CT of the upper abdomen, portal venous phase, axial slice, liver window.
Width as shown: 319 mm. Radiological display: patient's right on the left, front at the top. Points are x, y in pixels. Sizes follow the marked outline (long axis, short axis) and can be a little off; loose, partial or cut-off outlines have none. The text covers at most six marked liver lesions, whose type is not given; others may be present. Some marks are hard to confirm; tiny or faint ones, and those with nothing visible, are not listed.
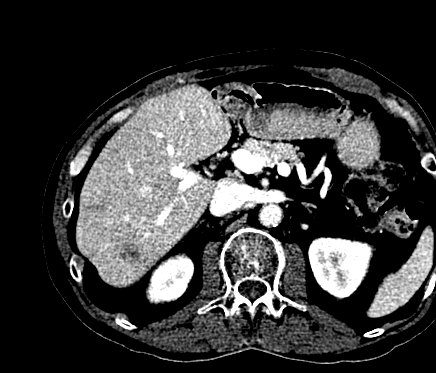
On this image: Ovoid hypoattenuating lesion in the right lobe, about 1.5 x 1.1 cm. Its attenuation is about 65 HU; the adjacent liver is about 100 HU.
Conclusion: Ovoid hypoattenuating lesion, 1.5 cm, in the right lobe.